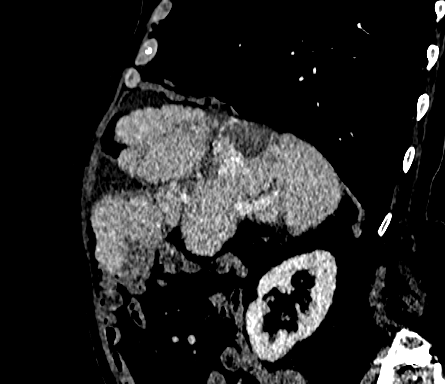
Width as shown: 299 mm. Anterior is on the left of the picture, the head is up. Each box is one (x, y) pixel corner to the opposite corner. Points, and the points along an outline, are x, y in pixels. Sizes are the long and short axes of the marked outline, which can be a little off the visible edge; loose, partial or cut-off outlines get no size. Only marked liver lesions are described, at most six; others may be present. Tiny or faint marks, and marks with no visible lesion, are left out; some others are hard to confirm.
CT of the liver, portal venous phase, sagittal reconstruction, liver window, W 150 L 80.
Description: Ovoid hypoattenuating, poorly enhancing lesion in the right hepatic lobe, abutting the liver capsule, about 3.4 x 2.4 cm. It is hypoattenuating to the liver parenchyma by about 35 HU (50 versus 85 HU). Its bounding box is (223, 122) to (272, 158).
Summary: Ovoid hypoattenuating, poorly enhancing lesion in the right hepatic lobe, 3.4 cm on this plane.